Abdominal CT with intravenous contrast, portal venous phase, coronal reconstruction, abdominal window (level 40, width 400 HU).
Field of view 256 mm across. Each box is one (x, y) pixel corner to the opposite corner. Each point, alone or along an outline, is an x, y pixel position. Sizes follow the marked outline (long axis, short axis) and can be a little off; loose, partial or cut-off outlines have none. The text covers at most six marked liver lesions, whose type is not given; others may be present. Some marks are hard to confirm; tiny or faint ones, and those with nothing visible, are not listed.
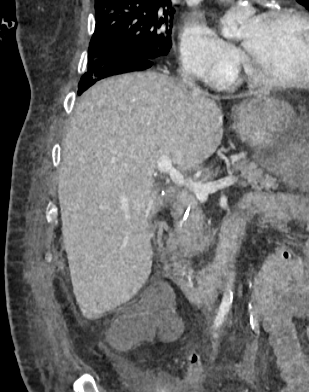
Description: No focal liver lesion is marked on this plane.